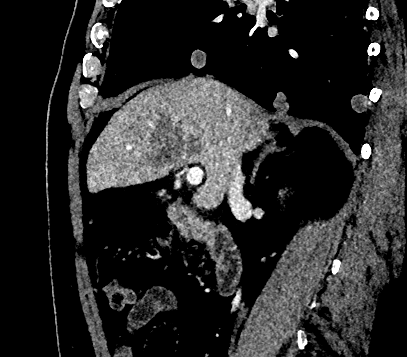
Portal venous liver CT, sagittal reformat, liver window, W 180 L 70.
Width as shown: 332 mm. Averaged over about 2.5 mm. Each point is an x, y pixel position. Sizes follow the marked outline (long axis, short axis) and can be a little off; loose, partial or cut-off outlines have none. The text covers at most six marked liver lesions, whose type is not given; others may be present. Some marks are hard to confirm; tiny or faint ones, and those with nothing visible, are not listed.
One marked liver lesion appears as two separate parts on this plane. (1a) Hypoattenuating part, 47 by 42 mm, in the liver, at (168, 143). (1b) Faintly hypoattenuating part, in the left liver lobe, at (135, 130). Part 1a's attenuation is about 55 HU; the adjacent liver is about 85 HU.